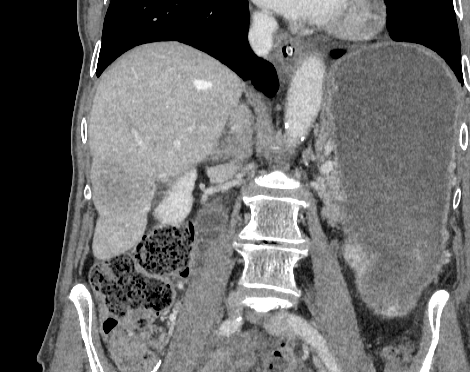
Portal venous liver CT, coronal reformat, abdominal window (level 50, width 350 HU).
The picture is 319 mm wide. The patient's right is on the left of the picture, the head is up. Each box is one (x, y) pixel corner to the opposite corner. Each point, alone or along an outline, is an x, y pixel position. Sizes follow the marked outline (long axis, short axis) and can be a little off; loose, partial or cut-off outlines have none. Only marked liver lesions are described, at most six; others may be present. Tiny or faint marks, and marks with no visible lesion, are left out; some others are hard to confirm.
- Findings: Hypoattenuating mass in the right lobe, about 40 by 32 mm.
- Appearance: Its attenuation is about 85 HU; the adjacent liver is about 105 HU.
- Position: Its outline runs through 108,160 118,161 119,163 126,165 131,171 140,174 149,181 150,189 147,197 138,208 127,212 122,212 107,208 99,203 96,197 95,183 97,167 103,161.
- Impression: Hypoattenuating mass, 4.0 cm, in the right lobe.